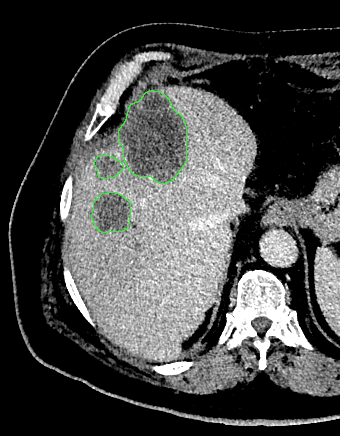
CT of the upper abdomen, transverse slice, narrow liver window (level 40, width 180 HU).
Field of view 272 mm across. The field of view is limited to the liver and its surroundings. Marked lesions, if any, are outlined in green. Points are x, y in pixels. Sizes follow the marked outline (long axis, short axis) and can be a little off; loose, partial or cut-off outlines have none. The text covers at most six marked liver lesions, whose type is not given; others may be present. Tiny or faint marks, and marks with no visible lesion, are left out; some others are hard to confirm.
Findings: This slice shows three marked areas that join into one lesion outside it. (1a) Hypoattenuating part, 74 x 54 mm, in the liver, at (154, 136). (1b) 33 x 32 mm rounded hypoattenuating part in the right lobe, at (111, 212). (1c) Hypoattenuating part, 22 x 18 mm, in the right lobe, at (107, 166). Part 1a's attenuation is about 20 HU; the adjacent liver is about 70 HU.